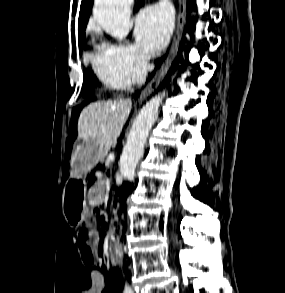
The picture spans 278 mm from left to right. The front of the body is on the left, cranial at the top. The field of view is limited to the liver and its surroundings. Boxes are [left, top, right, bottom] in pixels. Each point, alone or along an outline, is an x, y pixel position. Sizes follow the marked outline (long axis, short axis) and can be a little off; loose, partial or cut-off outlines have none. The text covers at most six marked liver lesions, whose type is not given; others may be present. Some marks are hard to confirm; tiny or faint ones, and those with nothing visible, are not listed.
Abdominal CT, portal venous phase, sagittal reconstruction, liver window.
A hypoattenuating lesion is seen mainly in the left lobe. It measures about 90 HU against about 110 HU in the liver around it. It lies at (89, 151).